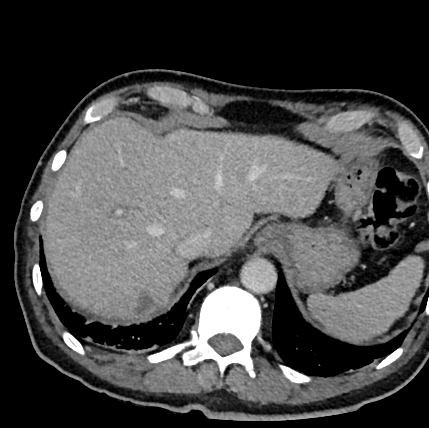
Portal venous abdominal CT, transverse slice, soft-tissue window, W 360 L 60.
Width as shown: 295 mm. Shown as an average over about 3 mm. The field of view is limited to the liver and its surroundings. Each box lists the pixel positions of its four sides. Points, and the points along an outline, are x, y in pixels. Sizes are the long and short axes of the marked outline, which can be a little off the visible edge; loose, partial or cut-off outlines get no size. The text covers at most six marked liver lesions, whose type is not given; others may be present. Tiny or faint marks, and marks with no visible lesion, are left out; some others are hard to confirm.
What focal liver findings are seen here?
A hypoattenuating, poorly enhancing lesion is seen in the right lobe, posteriorly.
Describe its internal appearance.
Its attenuation is about 40 HU; the adjacent liver is about 80 HU.
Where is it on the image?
Position: (148, 303).